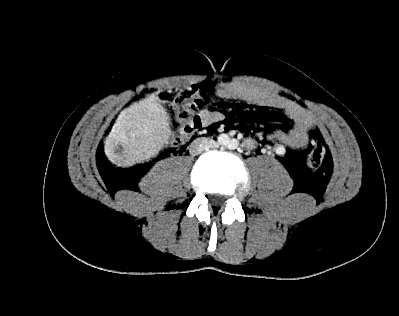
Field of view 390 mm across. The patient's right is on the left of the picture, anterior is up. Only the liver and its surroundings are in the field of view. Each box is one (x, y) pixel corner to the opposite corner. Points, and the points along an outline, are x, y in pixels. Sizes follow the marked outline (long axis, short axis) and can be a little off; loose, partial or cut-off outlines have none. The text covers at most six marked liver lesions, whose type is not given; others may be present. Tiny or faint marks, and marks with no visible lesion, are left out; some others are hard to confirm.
Abdominal CT, portal venous phase, axial slice, narrow liver window (level 60, width 160 HU).
Findings: There is a lesion in the right lobe. This slice passes near its lower end. It lies at (121, 155).
Impression: Lesion in the right lobe.